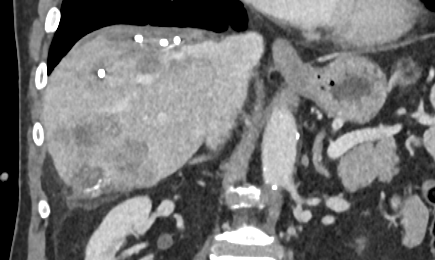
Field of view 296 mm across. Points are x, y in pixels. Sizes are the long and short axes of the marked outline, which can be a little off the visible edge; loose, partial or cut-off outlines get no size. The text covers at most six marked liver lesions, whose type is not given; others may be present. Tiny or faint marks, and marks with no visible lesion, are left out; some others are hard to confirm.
Liver CT with intravenous contrast, portal venous phase, coronal reformat, soft-tissue window.
This plane shows two marked liver lesions. (1) 76 x 60 mm hypoattenuating lesion in the right liver lobe, abutting the liver capsule, at (96, 156). (2) Lesion, in the right lobe, abutting the liver capsule, at (156, 52). Lesion 1 measures about 80 HU against about 115 HU in the liver around it. It shows heterogeneous contrast enhancement, from about 40 to 115 HU.